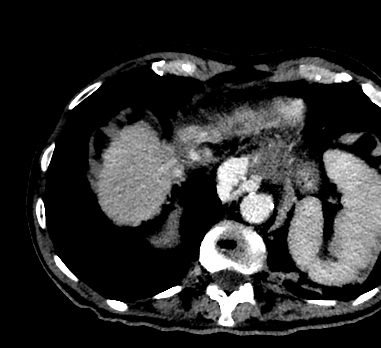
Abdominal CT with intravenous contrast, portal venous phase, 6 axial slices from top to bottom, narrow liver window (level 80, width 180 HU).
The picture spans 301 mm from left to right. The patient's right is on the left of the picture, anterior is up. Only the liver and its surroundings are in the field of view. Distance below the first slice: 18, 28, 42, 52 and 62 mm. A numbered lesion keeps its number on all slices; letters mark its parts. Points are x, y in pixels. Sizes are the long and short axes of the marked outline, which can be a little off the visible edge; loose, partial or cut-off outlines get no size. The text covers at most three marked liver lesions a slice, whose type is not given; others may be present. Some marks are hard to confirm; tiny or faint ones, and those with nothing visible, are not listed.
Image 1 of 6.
No liver lesion is outlined on this slice. Liver attenuation is about 90 HU.
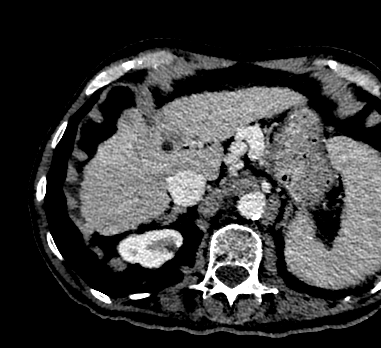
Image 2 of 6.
Two focal liver lesions are marked on this slice. (1) Poorly enhancing, hypoattenuating lesion, in the liver, at (172, 140). It is larger on the slices below. (2) Rounded hypoattenuating focal lesion, 1.1 x 1.1 cm, in the right hepatic lobe, subcapsular, at (128, 118). Lesion 1 is hypoattenuating to the liver parenchyma by about 35 HU (60 versus 95 HU).
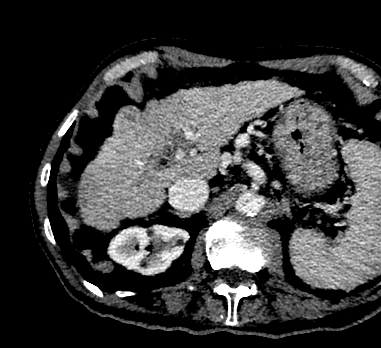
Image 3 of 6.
Two focal liver lesions are marked on this slice. (1) Faintly hypoattenuating lesion, in the liver, at (173, 140). (2) Hypoattenuating focal lesion, 1.2 x 1.0 cm, in the right hepatic lobe, at (128, 115). Lesion 1's attenuation is about 75 HU; the adjacent liver is about 90 HU.
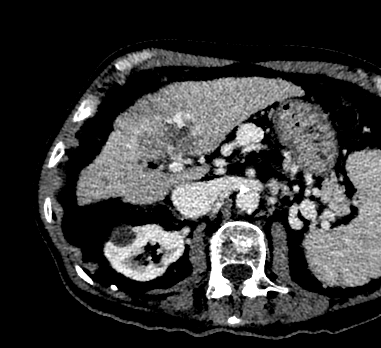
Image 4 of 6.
(1) There is a hypoattenuating mass in the liver, measuring about 4.5 x 3.0 cm. Its attenuation is about 75 HU; the adjacent liver is about 95 HU.
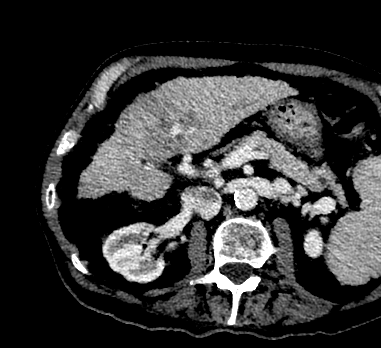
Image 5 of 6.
This slice shows two marked liver lesions. (1) Mildly hypoattenuating lesion, in the liver, at (159, 142). (3) Hypoattenuating focal lesion, in the liver, at (190, 119). Lesion 1's attenuation is about 85 HU; the adjacent liver is about 95 HU.
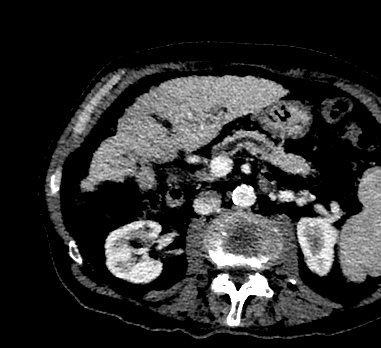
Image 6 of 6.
(4) Hypoattenuating lesion in the left liver lobe. Its attenuation is about 60 HU; the adjacent liver is about 100 HU. It lies at (216, 111).
Impression: These slices show four marked liver lesions in both lobes.